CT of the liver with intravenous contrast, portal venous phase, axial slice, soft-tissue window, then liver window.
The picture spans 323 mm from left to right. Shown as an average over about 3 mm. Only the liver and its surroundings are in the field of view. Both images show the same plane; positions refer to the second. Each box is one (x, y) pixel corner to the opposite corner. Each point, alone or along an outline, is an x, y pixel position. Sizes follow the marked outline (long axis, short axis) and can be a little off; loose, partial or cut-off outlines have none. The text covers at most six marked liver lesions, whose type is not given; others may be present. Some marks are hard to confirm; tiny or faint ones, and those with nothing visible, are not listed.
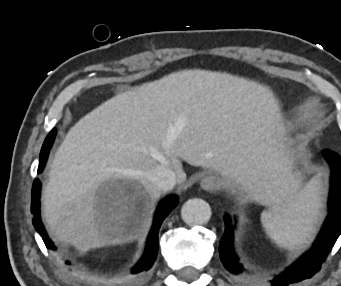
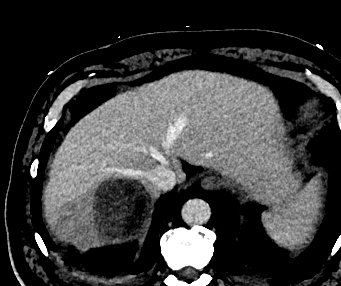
This slice shows a rounded hypoattenuating mass lesion mostly in the right hepatic lobe, abutting the liver capsule, about 68 x 62 mm. It measures about 25 HU against about 85 HU in the liver around it. Location on the image: (90, 178) to (152, 242).